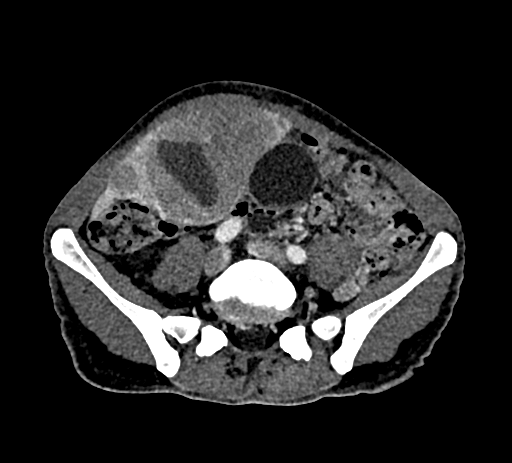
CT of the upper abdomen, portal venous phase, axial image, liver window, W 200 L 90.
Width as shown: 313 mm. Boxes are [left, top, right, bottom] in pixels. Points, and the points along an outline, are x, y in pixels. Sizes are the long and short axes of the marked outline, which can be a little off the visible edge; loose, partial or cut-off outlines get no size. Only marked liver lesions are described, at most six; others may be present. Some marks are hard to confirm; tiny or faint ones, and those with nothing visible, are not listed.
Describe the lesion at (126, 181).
Hypoattenuating lesion in the right liver lobe. Its attenuation is about 85 HU; the adjacent liver is about 105 HU.
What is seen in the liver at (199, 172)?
Hypoattenuating lesion in the liver, about 85 by 61 mm. Its attenuation is about 70 HU; the adjacent liver is about 90 HU. It enhances only in part, measuring from about 30 to 90 HU.